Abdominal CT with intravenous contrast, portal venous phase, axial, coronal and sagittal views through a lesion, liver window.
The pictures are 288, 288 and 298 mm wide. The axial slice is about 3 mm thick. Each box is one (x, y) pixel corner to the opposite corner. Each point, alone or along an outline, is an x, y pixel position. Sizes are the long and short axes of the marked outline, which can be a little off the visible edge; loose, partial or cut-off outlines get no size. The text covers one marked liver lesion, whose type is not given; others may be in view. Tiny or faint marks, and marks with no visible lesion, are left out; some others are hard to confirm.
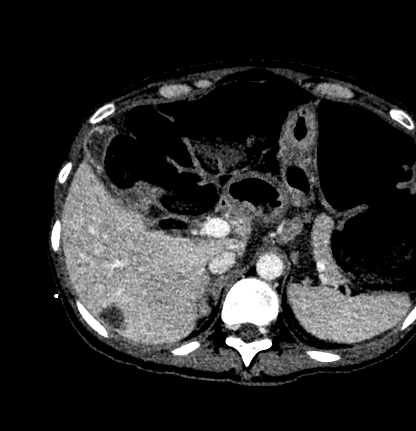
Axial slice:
This slice shows a poorly enhancing, hypoattenuating lesion in the right lobe, posteriorly, about 1.8 x 1.7 cm. It measures about 50 HU against about 130 HU in the liver around it. It lies within (99, 305) to (123, 328).
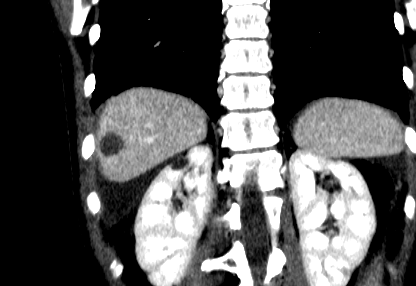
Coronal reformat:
1.8 x 1.7 cm. Its bounding box is (99, 132) to (123, 155).
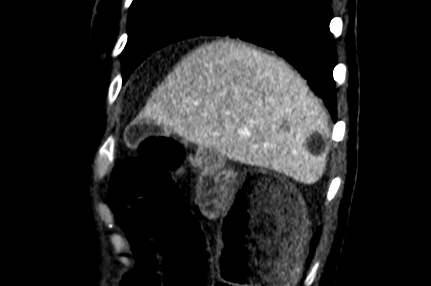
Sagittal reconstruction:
1.7 x 1.7 cm. Location on the image: (305, 132) to (328, 155).
Summary: The lesion spans 17 mm transverse, 17 mm anteroposterior and 17 mm craniocaudal, volume about 2.5 mL.